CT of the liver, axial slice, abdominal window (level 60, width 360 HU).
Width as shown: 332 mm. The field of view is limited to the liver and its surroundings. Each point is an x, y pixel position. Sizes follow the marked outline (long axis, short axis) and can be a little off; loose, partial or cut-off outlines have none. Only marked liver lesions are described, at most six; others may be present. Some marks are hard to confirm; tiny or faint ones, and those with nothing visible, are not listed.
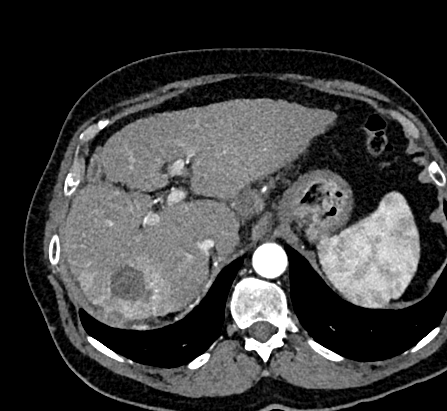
{"findings": "There is a hypoattenuating lesion in the right hepatic lobe, measuring about 3.0 x 2.5 cm.", "appearance": "It measures about 30 HU against about 80 HU in the liver around it.", "impression": "Hypoattenuating lesion in the right hepatic lobe, up to 3.0 cm here."}